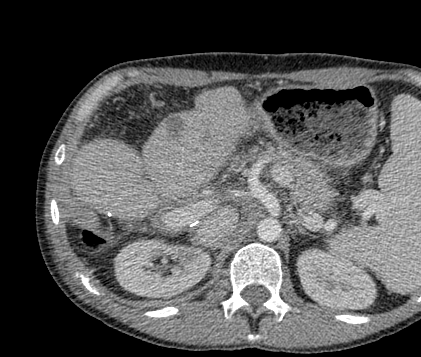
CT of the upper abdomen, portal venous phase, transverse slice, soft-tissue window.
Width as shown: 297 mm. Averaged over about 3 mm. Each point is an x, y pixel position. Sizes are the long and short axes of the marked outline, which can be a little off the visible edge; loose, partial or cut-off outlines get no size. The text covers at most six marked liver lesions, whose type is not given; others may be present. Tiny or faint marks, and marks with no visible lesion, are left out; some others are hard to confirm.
FINDINGS: Two marked liver lesions are seen on this slice. (1) Poorly enhancing, hypoattenuating lesion, 1.7 x 1.4 cm, in the liver, abutting the liver capsule, at (174, 125). (2) Hypoattenuating lesion, in the liver, at (207, 136). This slice passes near its lower end. Lesion 1 measures about 40 HU against about 90 HU in the liver around it.
IMPRESSION: Multiple liver lesions, up to 1.7 cm here.